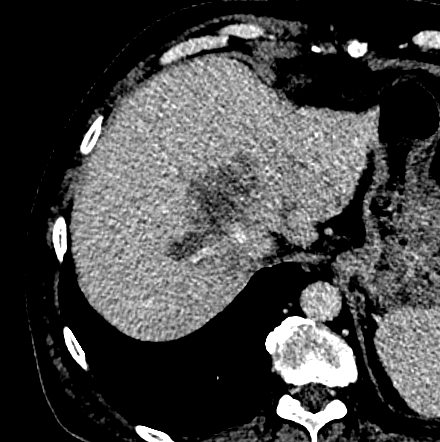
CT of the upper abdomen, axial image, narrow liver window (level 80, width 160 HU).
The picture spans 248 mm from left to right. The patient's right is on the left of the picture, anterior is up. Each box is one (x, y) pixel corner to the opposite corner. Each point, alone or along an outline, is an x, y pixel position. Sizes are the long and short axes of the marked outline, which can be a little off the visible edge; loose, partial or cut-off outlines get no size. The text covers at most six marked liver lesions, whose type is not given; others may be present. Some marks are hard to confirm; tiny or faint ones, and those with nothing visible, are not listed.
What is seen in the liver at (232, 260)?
Hypoattenuating lesion in the liver. It measures about 65 HU against about 90 HU in the liver around it.
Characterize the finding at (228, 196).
Large hypoattenuating mass in the liver. It measures about 60 HU against about 95 HU in the liver around it. Its attenuation is heterogeneous, from about 30 to 95 HU. It could be a cluster of lesions or two adjacent lesions that have merged.